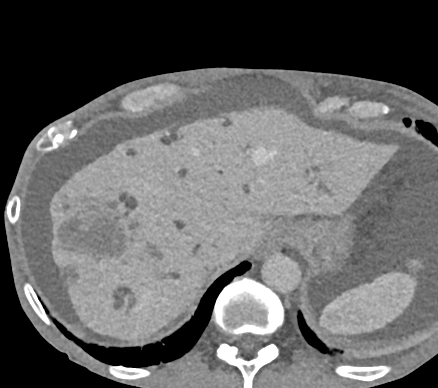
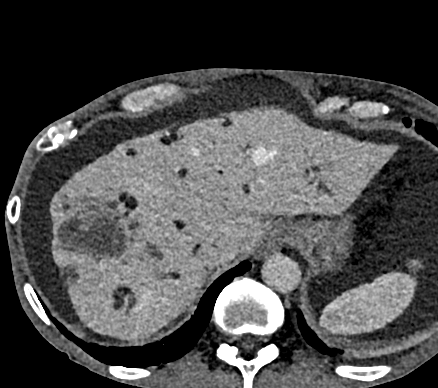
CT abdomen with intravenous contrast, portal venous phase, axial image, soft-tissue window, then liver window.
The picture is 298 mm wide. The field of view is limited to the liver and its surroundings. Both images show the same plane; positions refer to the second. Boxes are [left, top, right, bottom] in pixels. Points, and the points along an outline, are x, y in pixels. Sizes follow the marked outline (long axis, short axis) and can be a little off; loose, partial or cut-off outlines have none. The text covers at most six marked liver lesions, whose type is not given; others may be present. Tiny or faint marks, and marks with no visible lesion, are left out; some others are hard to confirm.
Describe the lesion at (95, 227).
Hypoattenuating mass lesion in the right lobe, about 57 x 46 mm. Its attenuation is about 50 HU; the adjacent liver is about 95 HU. It is partially enhancing, ranging from about 30 to 85 HU.
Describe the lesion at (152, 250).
Oval poorly enhancing, hypoattenuating lesion in the right lobe. This slice passes near its lower end. Its attenuation is about 45 HU; the adjacent liver is about 90 HU.
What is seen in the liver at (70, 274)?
Round hypoattenuating, poorly enhancing focal lesion in the right liver lobe, posteriorly, about 14 x 11 mm. It is hypoattenuating to the liver parenchyma by about 50 HU (45 versus 95 HU).